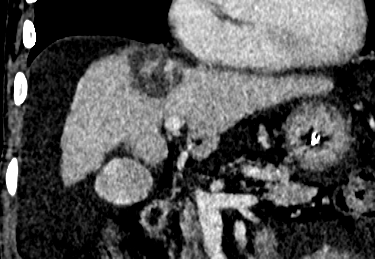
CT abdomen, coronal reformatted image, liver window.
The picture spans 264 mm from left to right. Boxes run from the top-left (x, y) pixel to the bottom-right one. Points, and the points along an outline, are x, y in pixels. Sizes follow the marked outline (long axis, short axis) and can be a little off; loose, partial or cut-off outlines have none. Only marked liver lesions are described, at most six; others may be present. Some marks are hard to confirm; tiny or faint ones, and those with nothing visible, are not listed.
- Findings: This plane shows a hypoattenuating lesion in the liver, subcapsular, about 44 x 35 mm.
- Appearance: Its attenuation is about 45 HU; the adjacent liver is about 95 HU.
- Position: Its outline runs through 137,43 152,44 153,46 161,48 167,55 166,67 168,70 175,67 176,65 179,65 181,68 183,73 182,81 178,84 172,84 166,96 147,97 132,89 130,86 127,54 130,48.
- Impression: Hypoattenuating lesion in the liver, up to 4.4 cm here.